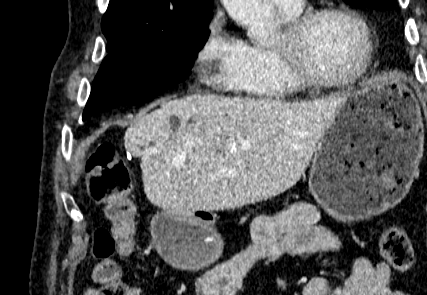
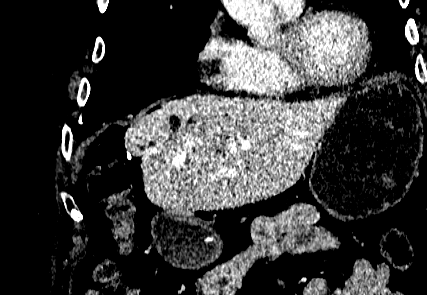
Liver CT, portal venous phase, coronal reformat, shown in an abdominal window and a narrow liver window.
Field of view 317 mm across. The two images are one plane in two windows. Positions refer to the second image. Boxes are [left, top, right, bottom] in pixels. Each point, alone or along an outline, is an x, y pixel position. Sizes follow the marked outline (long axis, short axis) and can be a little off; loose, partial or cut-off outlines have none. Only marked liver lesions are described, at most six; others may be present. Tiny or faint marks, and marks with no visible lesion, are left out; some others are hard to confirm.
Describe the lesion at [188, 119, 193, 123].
Hypoattenuating focal lesion in the liver, about 0.5 cm. It is too small to characterize.
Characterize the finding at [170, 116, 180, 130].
Oval hypoattenuating focal lesion in the liver, about 1.1 x 0.8 cm. It measures about 20 HU against about 125 HU in the liver around it. Its margin is well defined.